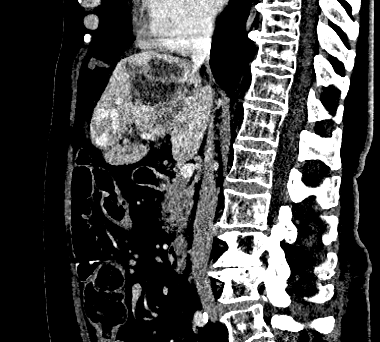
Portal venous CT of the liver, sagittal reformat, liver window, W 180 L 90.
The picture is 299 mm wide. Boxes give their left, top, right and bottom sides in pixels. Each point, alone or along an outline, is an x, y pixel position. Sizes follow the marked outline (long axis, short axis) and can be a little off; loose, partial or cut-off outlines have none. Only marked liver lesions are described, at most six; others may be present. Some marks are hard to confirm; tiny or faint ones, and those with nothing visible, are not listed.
On this image: Large hypoattenuating lesion mostly in the left hepatic lobe. Its attenuation is about 65 HU; the adjacent liver is about 115 HU. It enhances only in part, measuring from about 25 to 125 HU. Location on the image: (163, 83).
Conclusion: Large hypoattenuating lesion mostly in the left hepatic lobe on this plane.